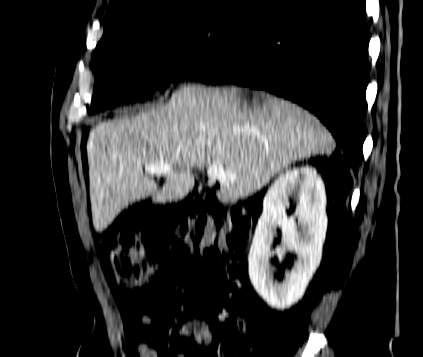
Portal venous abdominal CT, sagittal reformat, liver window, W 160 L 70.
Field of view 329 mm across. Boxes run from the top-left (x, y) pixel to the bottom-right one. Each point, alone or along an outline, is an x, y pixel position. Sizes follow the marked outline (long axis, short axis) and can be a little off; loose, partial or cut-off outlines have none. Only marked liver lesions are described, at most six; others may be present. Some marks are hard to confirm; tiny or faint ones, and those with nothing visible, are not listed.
{"findings": "There is a hypoattenuating focal lesion in the right lobe, subcapsular.", "appearance": "It measures about 45 HU against about 85 HU in the liver around it. It is partially enhancing, ranging from about 15 to 70 HU.", "position": "It lies at (246, 99).", "impression": "Hypoattenuating focal lesion in the right lobe on this plane."}